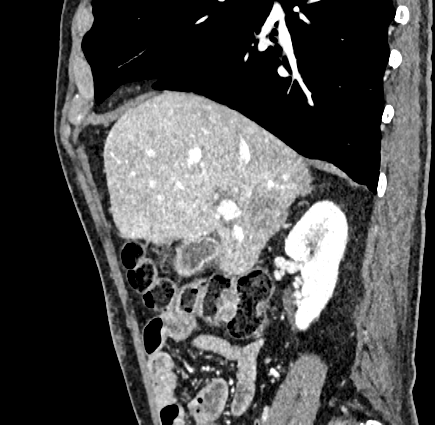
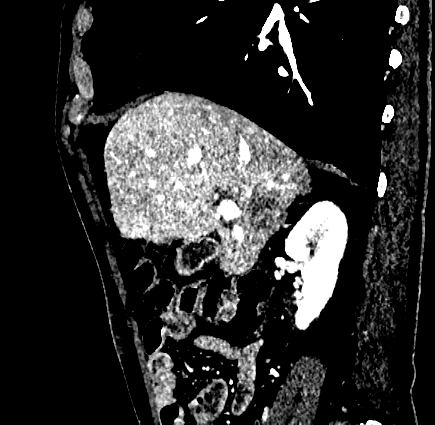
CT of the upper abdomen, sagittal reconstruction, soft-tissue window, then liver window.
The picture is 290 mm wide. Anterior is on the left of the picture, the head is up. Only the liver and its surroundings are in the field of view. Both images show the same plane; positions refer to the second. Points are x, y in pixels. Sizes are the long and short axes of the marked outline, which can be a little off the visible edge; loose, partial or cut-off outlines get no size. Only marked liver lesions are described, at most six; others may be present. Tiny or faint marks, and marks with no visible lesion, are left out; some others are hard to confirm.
There is a round hypoattenuating lesion in the right liver lobe, abutting the liver capsule, measuring about 2.6 x 2.4 cm. It measures about 90 HU against about 130 HU in the liver around it. It is heterogeneous, ranging from about 55 to 135 HU.